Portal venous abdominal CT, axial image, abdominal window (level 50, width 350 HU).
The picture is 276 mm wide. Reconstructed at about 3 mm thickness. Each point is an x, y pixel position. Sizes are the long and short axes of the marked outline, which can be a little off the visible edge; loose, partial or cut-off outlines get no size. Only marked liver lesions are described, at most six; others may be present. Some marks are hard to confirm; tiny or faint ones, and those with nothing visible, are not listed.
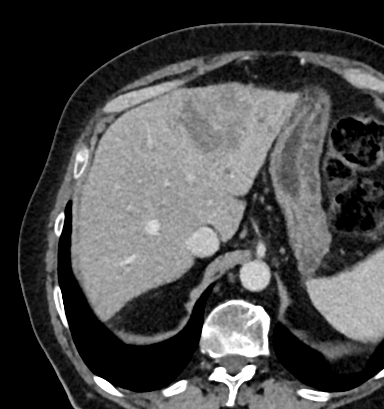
Findings: There is a hypoattenuating lesion in the left liver lobe, measuring about 55 by 47 mm. It measures about 70 HU against about 100 HU in the liver around it.
Summary: Hypoattenuating lesion in the left liver lobe, up to 5.5 cm here.